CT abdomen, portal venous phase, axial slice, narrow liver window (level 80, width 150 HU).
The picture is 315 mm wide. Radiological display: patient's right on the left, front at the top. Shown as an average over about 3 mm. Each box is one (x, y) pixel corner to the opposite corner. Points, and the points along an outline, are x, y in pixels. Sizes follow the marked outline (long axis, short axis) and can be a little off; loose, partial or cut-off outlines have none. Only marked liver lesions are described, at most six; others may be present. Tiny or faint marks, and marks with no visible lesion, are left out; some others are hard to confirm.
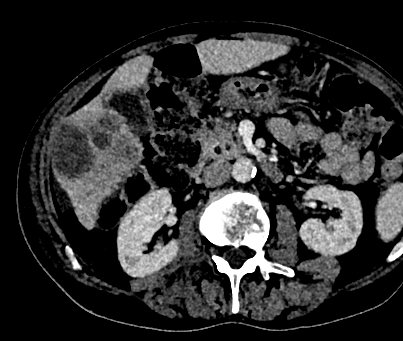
{"findings": "A large poorly enhancing, hypoattenuating lesion is seen in the right lobe. It is larger on the slices above.", "appearance": "Its attenuation is about 40 HU; the adjacent liver is about 75 HU. Its outline is notched, as when neighboring lesions touch.", "position": "(70, 152).", "impression": "Large poorly enhancing, hypoattenuating lesion in the right lobe on this slice."}